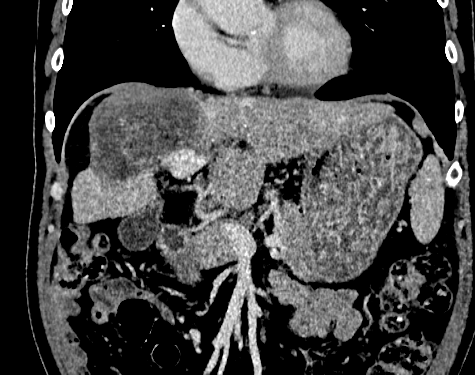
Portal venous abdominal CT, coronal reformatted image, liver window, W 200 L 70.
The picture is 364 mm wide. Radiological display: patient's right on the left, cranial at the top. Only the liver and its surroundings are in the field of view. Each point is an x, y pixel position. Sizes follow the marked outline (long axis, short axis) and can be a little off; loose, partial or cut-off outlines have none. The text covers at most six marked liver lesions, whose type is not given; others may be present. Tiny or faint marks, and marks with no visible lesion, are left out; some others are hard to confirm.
FINDINGS: This plane shows a hypoattenuating, poorly enhancing mass mostly in the right hepatic lobe, abutting the liver capsule, about 97 by 60 mm. It is hypoattenuating to the liver parenchyma by about 45 HU (45 versus 90 HU).
Conclusion: Hypoattenuating, poorly enhancing mass mostly in the right hepatic lobe, 9.7 cm on this plane.